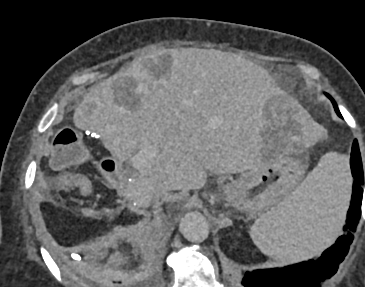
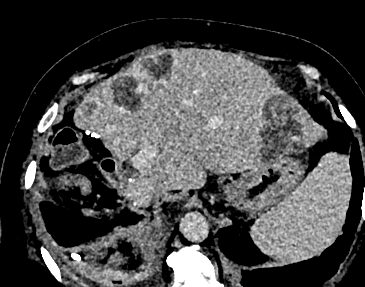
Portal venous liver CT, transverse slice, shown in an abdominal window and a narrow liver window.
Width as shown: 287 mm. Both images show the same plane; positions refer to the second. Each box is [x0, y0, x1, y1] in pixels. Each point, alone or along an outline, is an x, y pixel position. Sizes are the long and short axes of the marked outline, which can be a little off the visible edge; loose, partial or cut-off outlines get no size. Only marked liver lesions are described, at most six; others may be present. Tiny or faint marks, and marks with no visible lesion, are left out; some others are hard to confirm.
On this image: This slice shows four marked liver lesions. (1) Poorly enhancing, hypoattenuating lesion, 5.6 x 3.6 cm, in the liver, outline 276,95 284,95 290,98 297,107 297,118 302,125 301,141 304,145 303,156 301,160 282,160 276,163 266,164 262,162 260,158 260,131 266,123 263,108 266,102 271,97. (2) 3.0 x 2.4 cm poorly enhancing, hypoattenuating mass in the liver, outline 120,77 131,77 137,80 138,82 138,87 141,93 141,104 136,110 130,110 114,102 112,85 114,81. (3) 2.4 x 1.9 cm poorly enhancing, hypoattenuating focal lesion in the liver, outline 163,53 167,53 171,57 171,71 169,75 166,77 155,78 147,72 143,66 143,62 148,58 155,57. (4) Hypoattenuating lesion in the liver, at (89, 107). Lesion 1 is hypoattenuating to the liver parenchyma by about 30 HU (50 versus 80 HU).
Impression: Multiple liver lesions, up to 5.6 cm here. All are hypoattenuating to the liver.